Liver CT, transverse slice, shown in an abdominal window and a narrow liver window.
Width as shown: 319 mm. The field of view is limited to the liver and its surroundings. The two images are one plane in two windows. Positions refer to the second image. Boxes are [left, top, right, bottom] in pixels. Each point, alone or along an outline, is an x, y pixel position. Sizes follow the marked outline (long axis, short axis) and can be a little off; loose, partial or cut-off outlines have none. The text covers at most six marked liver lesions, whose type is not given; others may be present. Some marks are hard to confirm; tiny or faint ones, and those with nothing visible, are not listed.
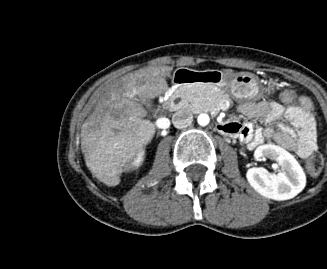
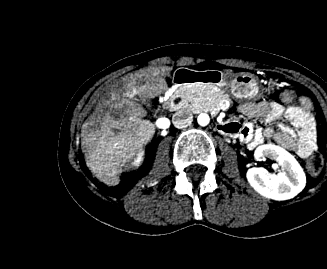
{"findings": "This slice shows two marked areas that join into one lesion outside it. (1a) Hypoattenuating part, in the right hepatic lobe, toward the front, at (112, 105). This slice passes near its lower end. (1b) Part, in the liver, at (144, 89). This slice passes near its lower end.", "appearance": "Part 1a is hypoattenuating to the liver parenchyma by about 25 HU (70 versus 95 HU)."}